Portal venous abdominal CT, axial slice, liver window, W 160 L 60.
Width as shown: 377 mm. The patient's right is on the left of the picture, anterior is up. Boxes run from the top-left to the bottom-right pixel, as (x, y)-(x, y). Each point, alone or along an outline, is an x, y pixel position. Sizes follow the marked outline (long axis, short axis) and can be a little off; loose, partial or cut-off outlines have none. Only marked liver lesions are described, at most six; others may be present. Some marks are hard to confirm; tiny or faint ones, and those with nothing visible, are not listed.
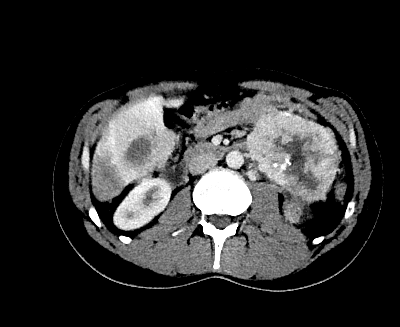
This slice shows two marked liver lesions. (1) Hypoattenuating, poorly enhancing lesion in the right lobe, at (139, 152). (2) Hypoattenuating lesion, in the right hepatic lobe, at (106, 177). Lesion 1 is hypoattenuating to the liver parenchyma by about 50 HU (50 versus 100 HU).